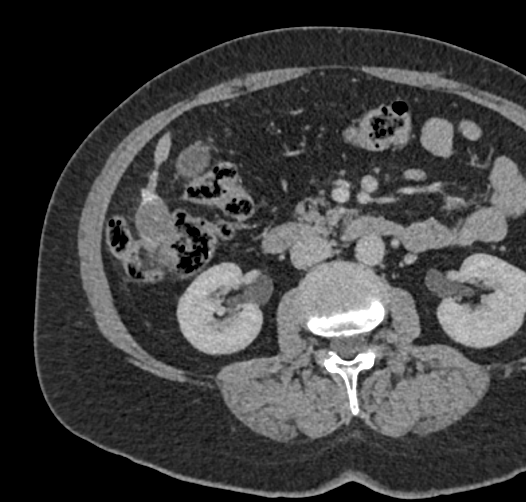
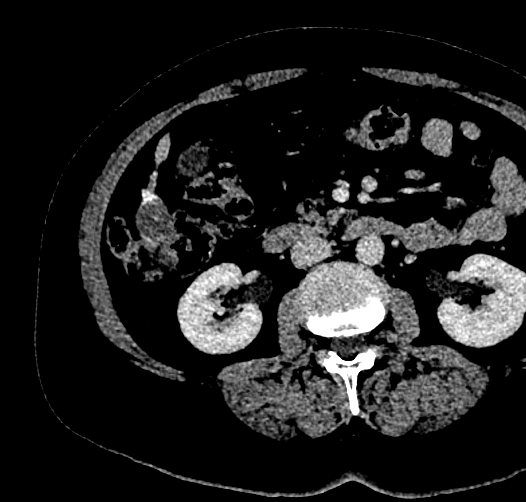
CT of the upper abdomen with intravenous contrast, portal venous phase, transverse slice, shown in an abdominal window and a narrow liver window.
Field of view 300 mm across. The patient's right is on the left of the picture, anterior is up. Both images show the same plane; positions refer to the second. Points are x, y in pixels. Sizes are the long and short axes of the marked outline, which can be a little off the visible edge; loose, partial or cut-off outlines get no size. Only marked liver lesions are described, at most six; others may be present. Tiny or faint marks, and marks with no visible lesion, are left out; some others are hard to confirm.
Rounded lesion in the right hepatic lobe, subcapsular, about 2.0 x 1.8 cm.